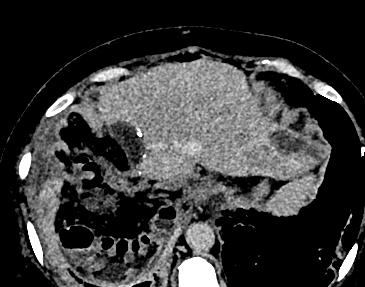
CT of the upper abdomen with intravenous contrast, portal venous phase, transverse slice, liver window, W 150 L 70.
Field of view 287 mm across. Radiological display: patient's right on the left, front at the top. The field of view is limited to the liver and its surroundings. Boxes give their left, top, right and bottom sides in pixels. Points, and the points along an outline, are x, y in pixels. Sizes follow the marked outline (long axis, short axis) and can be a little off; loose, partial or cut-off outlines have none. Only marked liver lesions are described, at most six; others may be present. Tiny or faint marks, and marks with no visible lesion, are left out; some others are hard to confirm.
Description: Hypoattenuating, poorly enhancing mass lesion in the liver, about 43 x 20 mm. Its attenuation is about 45 HU; the adjacent liver is about 75 HU. It lies within left=270, top=129, right=322, bottom=157.
Conclusion: Hypoattenuating, poorly enhancing mass lesion in the liver, up to 4.3 cm here.